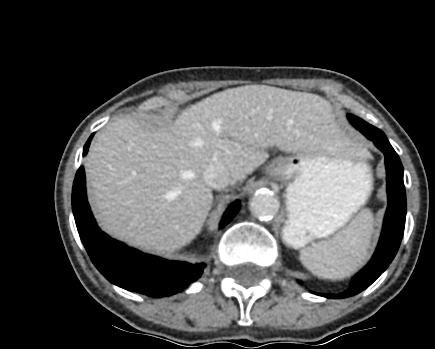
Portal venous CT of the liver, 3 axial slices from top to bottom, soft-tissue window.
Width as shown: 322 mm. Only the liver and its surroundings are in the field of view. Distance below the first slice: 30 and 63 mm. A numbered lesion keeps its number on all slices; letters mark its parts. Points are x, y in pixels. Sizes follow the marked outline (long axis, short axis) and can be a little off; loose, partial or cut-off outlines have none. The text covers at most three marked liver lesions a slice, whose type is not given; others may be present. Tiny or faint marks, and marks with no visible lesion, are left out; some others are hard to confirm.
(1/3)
No liver lesion is outlined on this slice. The liver measures about 110 HU.
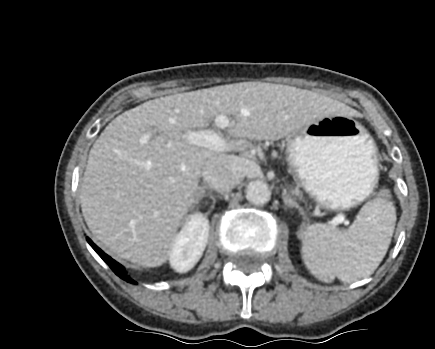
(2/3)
No marked lesion here. The liver measures about 105 HU.
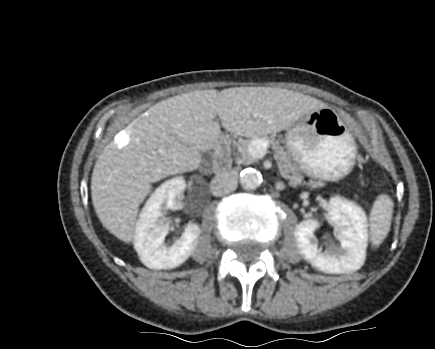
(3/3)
(1) Round markedly hyperattenuating lesion in the right hepatic lobe, about 1.2 x 1.1 cm. It contains markedly hyperattenuating material (over 300 HU). It lies at (122, 139).
Impression: One liver lesion is marked in the scan in the right lobe. It has a longest axial diameter of 12 mm over all slices, spans 12 mm from top to bottom and holds about 0.94 mL.